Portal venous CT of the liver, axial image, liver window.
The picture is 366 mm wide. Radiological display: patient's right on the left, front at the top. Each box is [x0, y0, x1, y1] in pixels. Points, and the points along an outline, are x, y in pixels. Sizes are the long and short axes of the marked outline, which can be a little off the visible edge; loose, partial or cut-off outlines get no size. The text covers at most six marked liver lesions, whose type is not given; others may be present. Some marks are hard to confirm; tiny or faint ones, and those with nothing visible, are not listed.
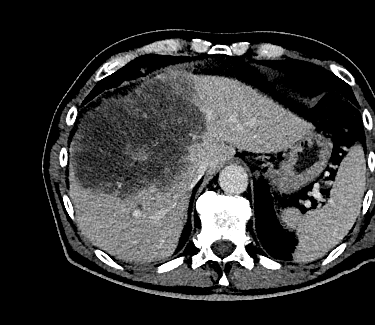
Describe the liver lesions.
This slice shows a hypoattenuating, poorly enhancing lesion mainly in the right lobe, about 15.1 x 10.6 cm.
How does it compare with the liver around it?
It measures about 35 HU against about 90 HU in the liver around it.
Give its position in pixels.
Its bounding box is [72, 75, 205, 199].